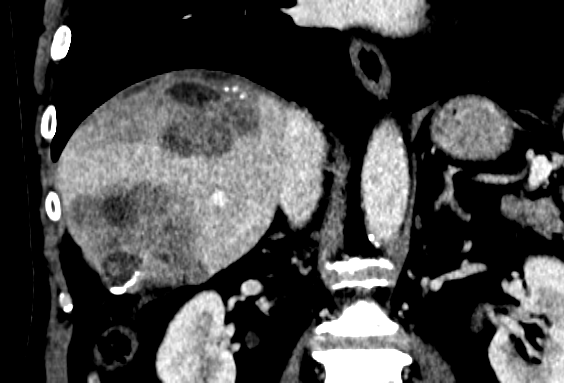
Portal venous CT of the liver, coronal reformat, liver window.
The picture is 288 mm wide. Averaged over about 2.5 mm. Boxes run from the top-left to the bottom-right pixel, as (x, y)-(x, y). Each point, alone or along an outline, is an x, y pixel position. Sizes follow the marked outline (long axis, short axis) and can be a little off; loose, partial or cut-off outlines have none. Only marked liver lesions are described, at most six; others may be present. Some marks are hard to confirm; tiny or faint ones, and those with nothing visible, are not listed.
There are three marked areas on this plane; they are parts of two liver lesions. (1) 80 by 57 mm oval hypoattenuating lesion in the right liver lobe, subcapsular, within (68, 182)-(208, 290). (2a) Hypoattenuating part, 63 by 48 mm, in the right liver lobe, within (141, 68)-(258, 157). (2b) Mildly hypoattenuating part in the right hepatic lobe, at (125, 124). Lesion 1 is hypoattenuating to the liver parenchyma by about 40 HU (65 versus 105 HU). It is partially enhancing, ranging from about 30 to 90 HU.